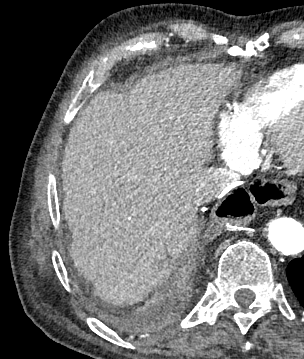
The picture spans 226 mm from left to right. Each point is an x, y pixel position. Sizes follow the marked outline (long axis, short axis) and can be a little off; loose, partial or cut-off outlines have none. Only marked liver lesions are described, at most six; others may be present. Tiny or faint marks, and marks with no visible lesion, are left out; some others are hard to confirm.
Abdominal CT, axial slice, abdominal window (level 40, width 400 HU).
{"findings": "Hypoattenuating lesion in the right lobe, toward the back, about 0.5 cm. It is too small to characterize.", "position": "It lies at (168, 256).", "impression": "Hypoattenuating lesion, 5 mm, in the right lobe."}